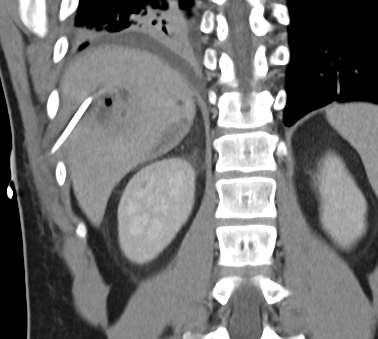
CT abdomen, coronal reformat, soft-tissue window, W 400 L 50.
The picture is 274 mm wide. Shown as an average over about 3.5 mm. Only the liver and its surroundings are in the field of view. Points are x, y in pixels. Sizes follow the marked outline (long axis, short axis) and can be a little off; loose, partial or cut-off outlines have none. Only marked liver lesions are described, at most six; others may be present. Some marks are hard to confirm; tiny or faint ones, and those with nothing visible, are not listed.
Findings: Two focal liver lesions are marked on this plane. (1) Hypoattenuating lesion in the right lobe, at (118, 119). (2) 3.6 x 1.5 cm hypoattenuating mass lesion in the right lobe, at (172, 133). Lesion 1 is hypoattenuating to the liver parenchyma by about 20 HU (60 versus 80 HU). Its attenuation is heterogeneous, from about 20 to 75 HU.
Summary: Multiple liver lesions in the right lobe.